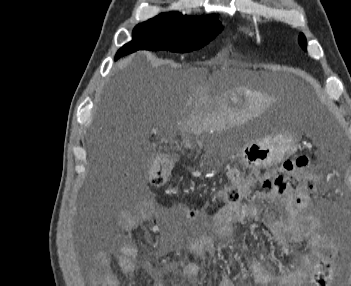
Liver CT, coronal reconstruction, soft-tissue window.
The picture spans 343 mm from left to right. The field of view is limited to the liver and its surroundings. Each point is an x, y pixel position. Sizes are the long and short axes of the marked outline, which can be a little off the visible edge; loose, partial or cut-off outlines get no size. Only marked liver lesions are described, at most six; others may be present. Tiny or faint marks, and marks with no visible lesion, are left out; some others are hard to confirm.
Description: A round hypoattenuating lesion is seen in the left lobe; it measures about 2.0 x 1.8 cm on this plane. It measures about 30 HU against about 55 HU in the liver around it.
Conclusion: Round hypoattenuating lesion in the left lobe, up to 2.0 cm here.